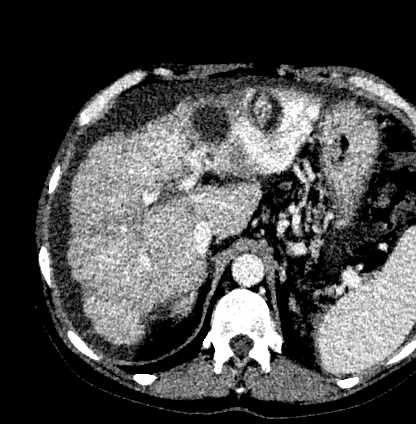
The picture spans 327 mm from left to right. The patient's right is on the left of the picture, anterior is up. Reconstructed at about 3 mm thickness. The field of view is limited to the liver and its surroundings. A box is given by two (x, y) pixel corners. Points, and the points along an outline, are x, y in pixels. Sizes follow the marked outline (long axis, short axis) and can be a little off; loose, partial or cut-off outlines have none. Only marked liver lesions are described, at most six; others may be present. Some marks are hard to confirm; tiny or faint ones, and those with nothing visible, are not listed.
Abdominal CT, portal venous phase, axial image, narrow liver window (level 70, width 160 HU).
Description: This slice shows two marked liver lesions. (1) Rounded hypoattenuating lesion, 35 by 31 mm, in the left lobe, outline (206, 104) (224, 107) (229, 115) (229, 133) (227, 137) (218, 145) (207, 144) (199, 140) (191, 127) (189, 119) (192, 111) (195, 107). (2) 33 by 26 mm hypoattenuating mass lesion in the left lobe, outline (257, 93) (267, 94) (274, 97) (279, 102) (281, 107) (282, 116) (279, 125) (272, 132) (264, 132) (254, 125) (249, 115) (249, 103) (253, 96). Lesion 1 measures about 25 HU against about 90 HU in the liver around it.
Conclusion: Two liver lesions in the left lobe, the largest 3.5 cm on this slice.